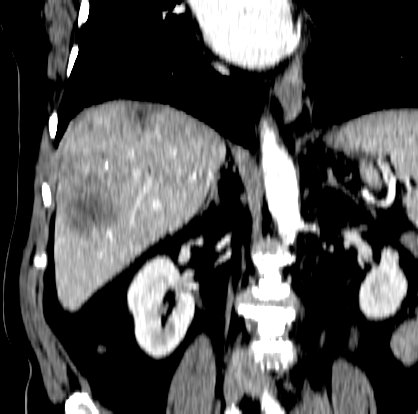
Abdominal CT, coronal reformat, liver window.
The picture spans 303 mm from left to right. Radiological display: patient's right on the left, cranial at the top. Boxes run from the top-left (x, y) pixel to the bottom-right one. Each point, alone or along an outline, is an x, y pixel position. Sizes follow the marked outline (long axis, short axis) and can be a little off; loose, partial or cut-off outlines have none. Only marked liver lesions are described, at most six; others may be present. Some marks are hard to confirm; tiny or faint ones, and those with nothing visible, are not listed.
Two marked liver lesions are seen on this plane. (1) Large hypoattenuating mass in the right lobe, at (87, 209). (2) 2.6 x 2.0 cm hypoattenuating focal lesion in the right liver lobe, subcapsular, within (124, 104) to (158, 130). Lesion 1 measures about 65 HU against about 90 HU in the liver around it.